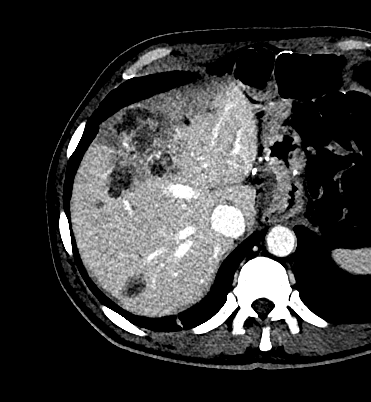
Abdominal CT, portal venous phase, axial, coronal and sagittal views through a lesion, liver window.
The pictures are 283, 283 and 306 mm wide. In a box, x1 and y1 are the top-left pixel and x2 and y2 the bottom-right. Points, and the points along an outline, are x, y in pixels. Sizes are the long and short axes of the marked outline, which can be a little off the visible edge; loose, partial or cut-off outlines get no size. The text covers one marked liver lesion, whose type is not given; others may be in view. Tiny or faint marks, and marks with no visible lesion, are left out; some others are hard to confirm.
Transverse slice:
This slice shows a hypoattenuating mass lesion mostly in the right hepatic lobe, about 76 by 57 mm. Its attenuation is about 75 HU; the adjacent liver is about 120 HU. It enhances unevenly, from about 40 to 115 HU. Its outline runs through 136,108 160,111 174,122 172,138 173,167 170,172 161,176 149,173 142,181 137,182 119,196 113,197 108,192 107,181 119,152 105,142 105,136 111,129 113,121 118,115 126,110.
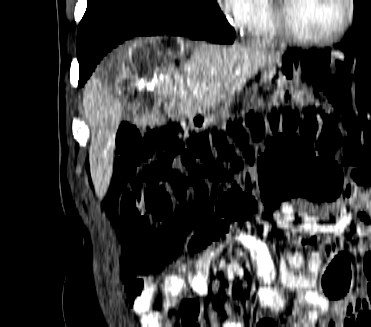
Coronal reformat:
Location on the image: (138, 70).
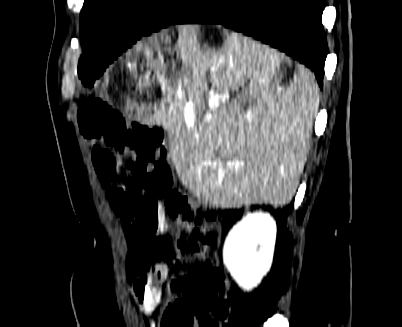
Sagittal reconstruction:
75 by 48 mm. Outline: 163,28 176,28 175,50 185,67 184,78 180,78 174,86 164,86 163,105 159,105 153,113 146,113 145,117 132,113 131,109 119,109 108,97 111,67 132,47 139,47 143,39 154,39.
Impression: Hypoattenuating mass lesion mostly in the right hepatic lobe.